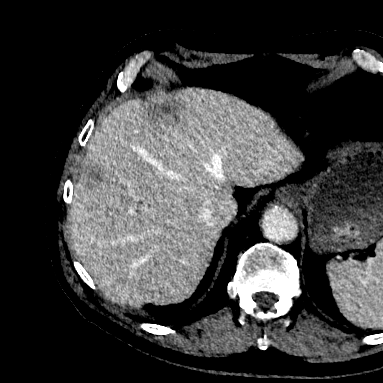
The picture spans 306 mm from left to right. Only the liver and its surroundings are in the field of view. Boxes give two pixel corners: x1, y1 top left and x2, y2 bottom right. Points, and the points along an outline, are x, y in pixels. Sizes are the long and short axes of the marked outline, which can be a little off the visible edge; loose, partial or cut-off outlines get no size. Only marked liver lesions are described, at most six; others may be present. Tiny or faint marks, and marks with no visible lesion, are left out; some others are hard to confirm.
Liver CT with intravenous contrast, portal venous phase, transverse slice, narrow liver window (level 80, width 160 HU).
FINDINGS: This slice shows two marked liver lesions. (1) Hypoattenuating mass, 30 by 20 mm, in the liver, outline 165,101 174,102 181,107 179,119 173,125 162,125 156,127 146,120 145,109 150,104. (2) Hypoattenuating lesion, in the right hepatic lobe, at (93, 175). Lesion 1 measures about 70 HU against about 95 HU in the liver around it.
Summary: Two liver lesions on this slice.